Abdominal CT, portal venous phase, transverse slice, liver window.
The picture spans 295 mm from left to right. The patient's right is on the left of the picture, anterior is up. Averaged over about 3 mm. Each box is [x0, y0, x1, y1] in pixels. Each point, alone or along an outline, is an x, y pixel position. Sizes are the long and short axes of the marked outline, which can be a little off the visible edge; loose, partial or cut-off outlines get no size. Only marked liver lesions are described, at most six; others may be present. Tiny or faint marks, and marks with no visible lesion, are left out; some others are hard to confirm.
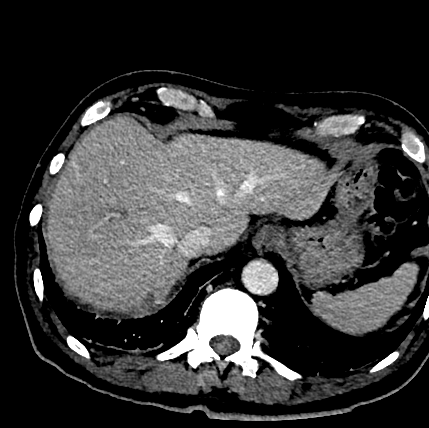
FINDINGS: A hypoattenuating, poorly enhancing lesion is seen in the right lobe, posteriorly. It is larger on the slices below. Its attenuation is about 50 HU; the adjacent liver is about 80 HU. It lies at (149, 300).
Summary: Hypoattenuating, poorly enhancing lesion in the right lobe.